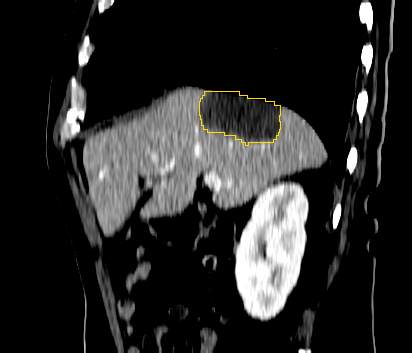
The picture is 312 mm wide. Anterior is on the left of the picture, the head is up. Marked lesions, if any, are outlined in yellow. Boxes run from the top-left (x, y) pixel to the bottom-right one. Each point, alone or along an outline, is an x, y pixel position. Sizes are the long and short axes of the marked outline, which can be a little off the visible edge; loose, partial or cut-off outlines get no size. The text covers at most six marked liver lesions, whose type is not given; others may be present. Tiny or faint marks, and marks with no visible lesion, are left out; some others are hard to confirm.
CT of the upper abdomen, portal venous phase, sagittal reconstruction, liver window.
On this image: This plane shows a hypoattenuating lesion in the right liver lobe, about 64 by 36 mm. It is hypoattenuating to the liver parenchyma by about 60 HU (30 versus 90 HU). It is well circumscribed.
Summary: Hypoattenuating lesion, 6.4 cm, in the right liver lobe.